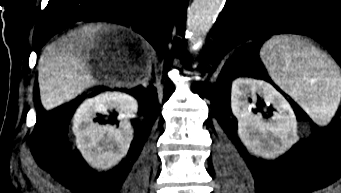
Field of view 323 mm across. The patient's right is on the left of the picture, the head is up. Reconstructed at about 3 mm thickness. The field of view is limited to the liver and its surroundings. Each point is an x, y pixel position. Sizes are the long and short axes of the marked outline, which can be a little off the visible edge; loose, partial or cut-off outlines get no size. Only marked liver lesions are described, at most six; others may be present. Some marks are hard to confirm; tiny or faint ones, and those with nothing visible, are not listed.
CT of the liver with intravenous contrast, portal venous phase, coronal reformat, narrow liver window (level 80, width 160 HU).
{"findings": "A poorly enhancing, hypoattenuating lesion is seen mainly in the right lobe; it measures about 65 x 60 mm on this plane.", "appearance": "It measures about 35 HU against about 85 HU in the liver around it.", "impression": "Poorly enhancing, hypoattenuating lesion, 6.5 cm, mainly in the right lobe."}